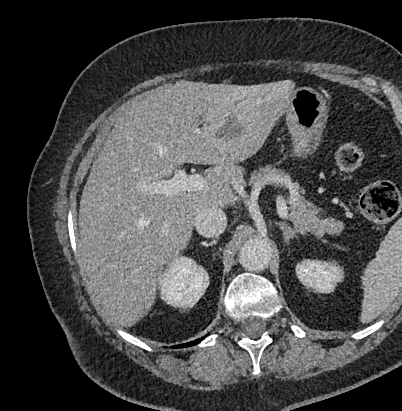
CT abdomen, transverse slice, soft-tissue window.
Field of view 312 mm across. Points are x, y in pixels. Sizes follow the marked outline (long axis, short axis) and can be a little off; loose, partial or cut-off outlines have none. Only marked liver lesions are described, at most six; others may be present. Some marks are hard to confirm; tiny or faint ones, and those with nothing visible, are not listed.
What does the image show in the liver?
This slice shows a hypoattenuating lesion in the left hepatic lobe, about 23 by 19 mm.
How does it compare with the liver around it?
Its attenuation is about 35 HU; the adjacent liver is about 80 HU.